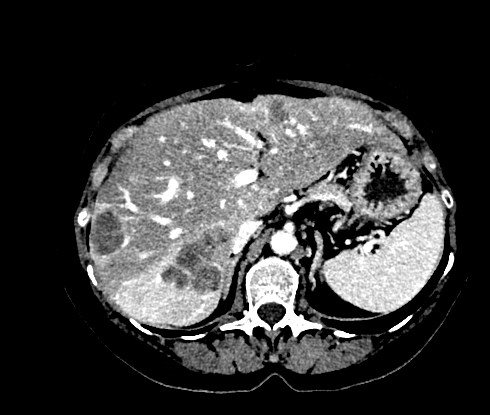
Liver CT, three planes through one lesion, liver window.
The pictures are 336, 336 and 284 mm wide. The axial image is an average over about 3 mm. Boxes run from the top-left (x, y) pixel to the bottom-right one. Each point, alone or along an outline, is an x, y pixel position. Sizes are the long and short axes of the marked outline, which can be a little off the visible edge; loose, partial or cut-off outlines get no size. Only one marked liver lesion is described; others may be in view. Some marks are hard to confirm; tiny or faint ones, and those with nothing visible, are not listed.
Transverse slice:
Oval hypoattenuating mass in the right lobe, about 31 by 23 mm. It measures about 60 HU against about 90 HU in the liver around it. Its outline runs through 107,211 111,212 118,219 121,225 123,241 121,245 114,251 107,254 99,254 94,251 91,244 92,224 97,215.
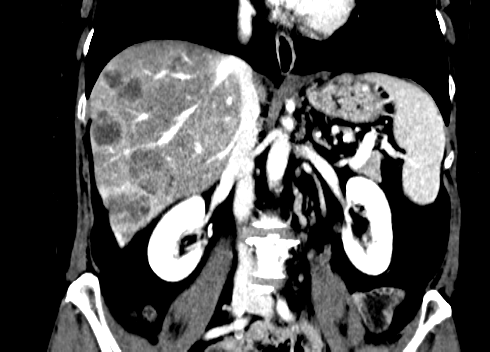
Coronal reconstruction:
25 by 22 mm. Its edge follows 99,112 107,112 108,114 113,115 121,124 121,138 119,142 115,143 114,145 97,145 92,139 92,123.
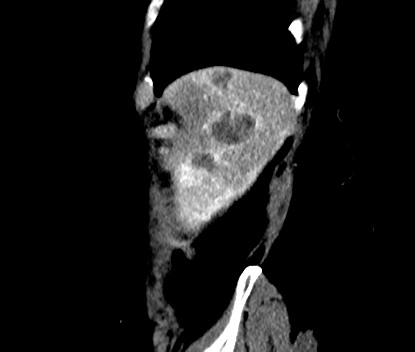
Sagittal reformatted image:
31 by 23 mm. Outline: 225,112 231,112 232,114 235,112 240,112 241,114 248,114 253,118 254,127 252,133 244,142 235,143 234,145 222,145 221,143 217,142 212,135 212,124.
Conclusion: The lesion is 2.3 x 3.0 x 2.3 cm in extent (transverse x anteroposterior x craniocaudal), about 9 mL.